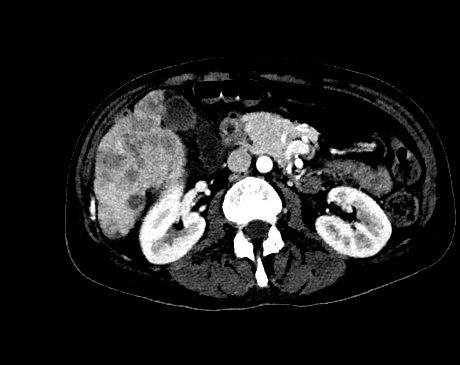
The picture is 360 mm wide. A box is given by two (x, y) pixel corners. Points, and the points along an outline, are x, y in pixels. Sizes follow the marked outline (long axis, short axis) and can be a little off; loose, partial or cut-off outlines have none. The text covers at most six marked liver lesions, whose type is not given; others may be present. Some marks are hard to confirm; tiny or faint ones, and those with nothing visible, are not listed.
CT abdomen, axial slice, narrow liver window (level 80, width 150 HU).
This slice shows three marked liver lesions. (1) Large hypoattenuating mass lesion, in the right liver lobe, at (140, 138). It is larger on the slices above. (2) Round hypoattenuating lesion, 14 by 12 mm, in the right hepatic lobe, outline (133, 194) (138, 194) (143, 199) (141, 206) (136, 209) (129, 207) (127, 204) (127, 200). (3) Hypoattenuating lesion in the right lobe, toward the back, subcapsular, at (113, 234). Lesion 1 measures about 80 HU against about 100 HU in the liver around it. It could be a cluster of lesions or two adjacent lesions that have merged.